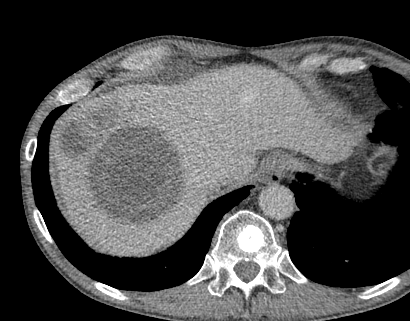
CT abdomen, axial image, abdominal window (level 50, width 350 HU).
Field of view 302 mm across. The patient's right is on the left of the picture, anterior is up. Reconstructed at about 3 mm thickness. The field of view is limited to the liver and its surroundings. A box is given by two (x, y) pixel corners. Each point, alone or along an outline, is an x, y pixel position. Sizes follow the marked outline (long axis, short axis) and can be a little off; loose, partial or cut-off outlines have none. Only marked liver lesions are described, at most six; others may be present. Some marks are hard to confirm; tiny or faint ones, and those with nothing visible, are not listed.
Findings: There is a hypoattenuating mass mainly in the right lobe, measuring about 102 by 73 mm. It measures about 35 HU against about 90 HU in the liver around it. Outline: (103, 106) (116, 110) (119, 126) (154, 127) (174, 146) (182, 172) (183, 191) (169, 211) (145, 222) (122, 221) (112, 217) (97, 204) (89, 187) (88, 167) (96, 148) (77, 156) (68, 155) (62, 150) (59, 138) (63, 126) (70, 121) (80, 121).
Impression: Hypoattenuating mass, 10.2 cm, mainly in the right lobe.